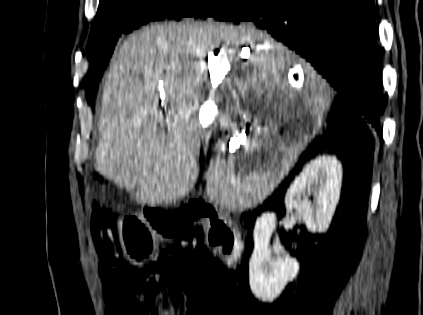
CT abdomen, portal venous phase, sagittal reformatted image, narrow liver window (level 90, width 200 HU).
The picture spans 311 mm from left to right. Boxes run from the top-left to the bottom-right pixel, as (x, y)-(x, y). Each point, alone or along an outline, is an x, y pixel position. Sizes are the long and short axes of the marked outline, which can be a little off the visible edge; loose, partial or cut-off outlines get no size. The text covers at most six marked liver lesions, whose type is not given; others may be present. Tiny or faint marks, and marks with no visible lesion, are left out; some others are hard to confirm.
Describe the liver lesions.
A large hypoattenuating mass is seen in the right liver lobe, subcapsular.
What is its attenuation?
It measures about 65 HU against about 105 HU in the liver around it. Its attenuation is heterogeneous, from about 35 to 115 HU. Its outline is notched, as when neighboring lesions touch. It contains markedly hyperattenuating material (over 1000 HU) at (242, 136).
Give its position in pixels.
It lies at (273, 127).